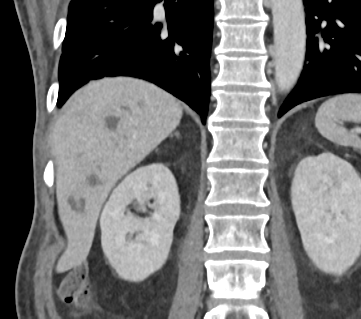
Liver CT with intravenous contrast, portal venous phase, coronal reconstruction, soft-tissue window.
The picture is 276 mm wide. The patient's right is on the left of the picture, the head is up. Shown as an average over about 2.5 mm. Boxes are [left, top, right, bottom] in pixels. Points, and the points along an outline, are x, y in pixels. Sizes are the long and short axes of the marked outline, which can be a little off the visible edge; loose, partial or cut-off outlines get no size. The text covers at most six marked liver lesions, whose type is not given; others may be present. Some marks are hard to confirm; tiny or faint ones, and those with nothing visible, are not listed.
On this image: Four focal liver lesions are marked on this plane. (1) Ovoid hypoattenuating lesion, 18 by 13 mm, in the right lobe, outline 70,196 82,197 85,200 84,213 77,213 73,211 67,201 68,197. (2) Hypoattenuating lesion, 13 by 12 mm, in the right liver lobe, outline 110,115 116,116 118,118 115,130 109,130 105,126 105,118 106,116. (3) Rounded hypoattenuating lesion, 11 by 10 mm, in the right lobe, outline 92,174 96,175 100,180 100,183 96,186 90,186 87,181 88,176. (4) 5 mm hypoattenuating focal lesion in the right lobe, within [138, 102, 143, 106]. Lesion 4 is too small to characterize. Lesion 1 measures about 40 HU against about 100 HU in the liver around it. Its margin is well defined.
Impression: Four liver lesions in the right lobe, the largest 1.8 cm on this plane. All are hypoattenuating to the liver.